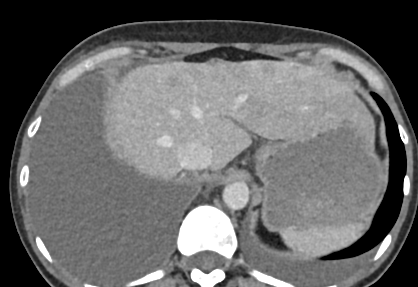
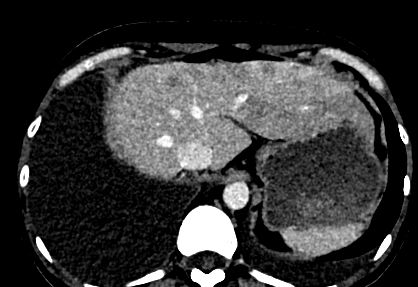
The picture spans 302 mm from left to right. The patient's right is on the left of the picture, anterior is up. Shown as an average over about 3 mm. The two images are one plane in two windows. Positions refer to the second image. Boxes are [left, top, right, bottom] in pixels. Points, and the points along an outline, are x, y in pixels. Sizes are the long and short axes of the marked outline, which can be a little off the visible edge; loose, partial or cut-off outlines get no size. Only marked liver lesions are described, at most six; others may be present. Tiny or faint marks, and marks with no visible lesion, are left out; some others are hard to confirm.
CT abdomen with intravenous contrast, portal venous phase, axial slice, shown in an abdominal window and a narrow liver window.
Hypoattenuating lesion in the left hepatic lobe, about 8 mm. It is too small to characterize. Its bounding box is [168, 77, 177, 86].